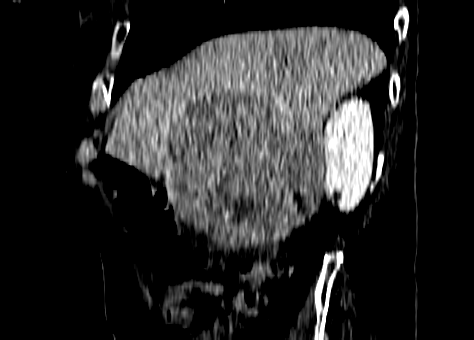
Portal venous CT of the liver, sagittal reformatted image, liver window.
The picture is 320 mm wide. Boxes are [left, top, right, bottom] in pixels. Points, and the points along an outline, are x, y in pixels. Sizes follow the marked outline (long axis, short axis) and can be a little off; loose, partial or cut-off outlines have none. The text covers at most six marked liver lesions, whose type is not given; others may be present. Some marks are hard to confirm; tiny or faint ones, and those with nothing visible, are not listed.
This plane shows a large hypoattenuating mass in the right liver lobe, subcapsular. Its attenuation is about 90 HU; the adjacent liver is about 120 HU. It enhances unevenly, from about 50 to 120 HU. It lies at (240, 184).